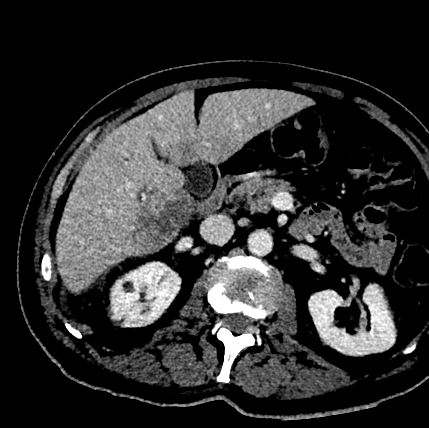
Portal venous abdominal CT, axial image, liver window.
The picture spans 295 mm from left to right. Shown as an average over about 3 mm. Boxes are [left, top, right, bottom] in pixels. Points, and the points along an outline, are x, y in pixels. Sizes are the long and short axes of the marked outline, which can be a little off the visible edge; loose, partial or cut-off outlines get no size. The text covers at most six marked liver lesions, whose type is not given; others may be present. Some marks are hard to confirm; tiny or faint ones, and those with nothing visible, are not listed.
Two marked liver lesions are seen on this slice. (1) Hypoattenuating, poorly enhancing mass, 4.8 x 2.9 cm, mainly in the right lobe, subcapsular, within [134, 193, 194, 251]. (2) 1.4 x 1.1 cm hypoattenuating lesion in the liver, within [178, 142, 195, 160]. Lesion 1's attenuation is about 55 HU; the adjacent liver is about 90 HU.